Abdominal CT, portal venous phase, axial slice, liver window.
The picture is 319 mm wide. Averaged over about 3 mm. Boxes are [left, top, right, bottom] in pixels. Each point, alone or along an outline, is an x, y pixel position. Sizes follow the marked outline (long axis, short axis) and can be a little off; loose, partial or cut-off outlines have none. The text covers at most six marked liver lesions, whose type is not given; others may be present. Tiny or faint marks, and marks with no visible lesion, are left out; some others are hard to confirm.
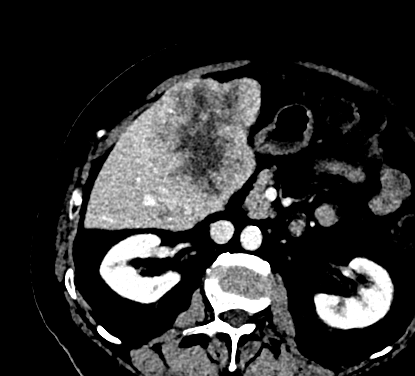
{"findings": "A lobulated hypoattenuating lesion is seen mostly in the left hepatic lobe; it measures about 92 by 72 mm overall on this slice.", "appearance": "It measures about 55 HU against about 95 HU in the liver around it. It enhances only in part, measuring from about 25 to 90 HU. It could be a cluster of lesions or two adjacent lesions that have merged.", "position": "Its bounding box is [155, 82, 250, 195].", "impression": "Lobulated hypoattenuating lesion mostly in the left hepatic lobe, up to 9.2 cm here."}